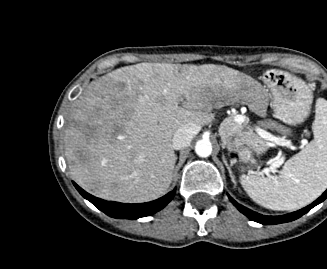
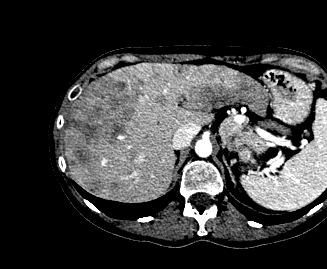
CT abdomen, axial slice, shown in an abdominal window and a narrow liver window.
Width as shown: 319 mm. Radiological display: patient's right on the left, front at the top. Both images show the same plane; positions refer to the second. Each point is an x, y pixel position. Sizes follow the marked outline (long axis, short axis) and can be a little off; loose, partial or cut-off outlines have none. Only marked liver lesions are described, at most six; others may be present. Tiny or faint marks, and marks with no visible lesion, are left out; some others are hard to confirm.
At least five marked liver lesions are seen on this slice. (1) Large lobulated hypoattenuating lesion, in the right hepatic lobe, at (110, 111). (2) Large hypoattenuating mass in the liver, at (204, 97). (3) 1.0 x 0.9 cm hypoattenuating lesion in the liver, at (161, 100). (4) Hypoattenuating lesion in the left lobe, at (179, 70). (5) Hypoattenuating focal lesion, 0.4 cm, in the right liver lobe, toward the back, at (114, 185). At this size, lesion 5 is too small to characterize. Lesion 1 is hypoattenuating to the liver parenchyma by about 25 HU (80 versus 105 HU). It may consist of adjoining lesions.